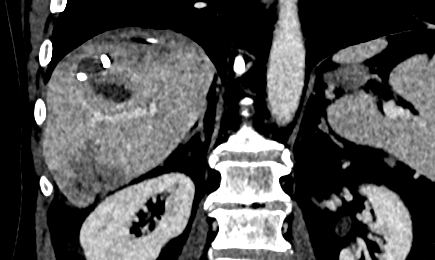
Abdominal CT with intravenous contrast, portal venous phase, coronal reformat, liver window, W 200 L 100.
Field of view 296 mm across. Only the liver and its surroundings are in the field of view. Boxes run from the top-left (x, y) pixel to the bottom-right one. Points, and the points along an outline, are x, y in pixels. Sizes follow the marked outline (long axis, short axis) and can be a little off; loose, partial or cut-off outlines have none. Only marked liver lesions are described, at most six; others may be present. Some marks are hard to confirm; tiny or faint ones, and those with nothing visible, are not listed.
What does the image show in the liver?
There are three marked areas on this plane; they are parts of two liver lesions. (1) Hypoattenuating mass lesion, 46 by 40 mm, in the right hepatic lobe, within (59, 143) to (126, 202). (2a) Hypoattenuating part in the right hepatic lobe, subcapsular, at (139, 53). (2b) Hypoattenuating part, 44 by 20 mm, in the right liver lobe, within (77, 53) to (130, 102).
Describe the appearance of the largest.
Lesion 1 is hypoattenuating to the liver parenchyma by about 35 HU (80 versus 115 HU).